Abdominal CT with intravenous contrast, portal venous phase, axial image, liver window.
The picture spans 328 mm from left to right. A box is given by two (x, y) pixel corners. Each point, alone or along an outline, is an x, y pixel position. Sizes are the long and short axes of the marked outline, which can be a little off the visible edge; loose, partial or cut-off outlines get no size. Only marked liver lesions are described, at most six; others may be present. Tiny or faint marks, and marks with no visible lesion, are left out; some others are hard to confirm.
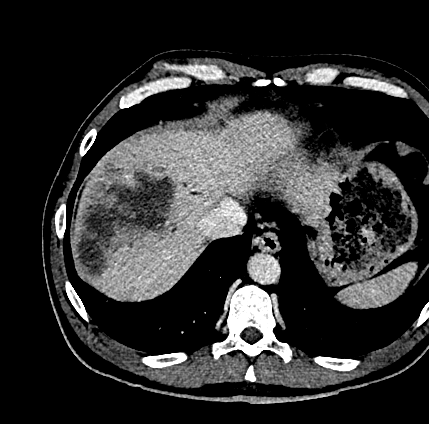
Findings: Hypoattenuating lesion mostly in the right hepatic lobe, about 10.0 x 6.6 cm overall. Its attenuation is about 35 HU; the adjacent liver is about 85 HU. It enhances only in part, measuring from about 10 to 75 HU. Its outline is notched, as when neighboring lesions touch. Location on the image: (75, 163)-(174, 276).
IMPRESSION: Hypoattenuating lesion mostly in the right hepatic lobe, up to 10.0 cm here.